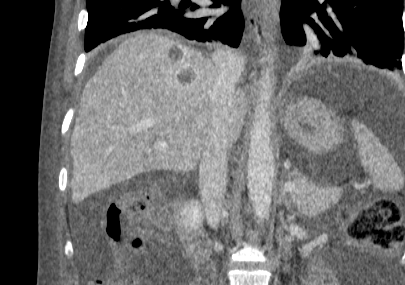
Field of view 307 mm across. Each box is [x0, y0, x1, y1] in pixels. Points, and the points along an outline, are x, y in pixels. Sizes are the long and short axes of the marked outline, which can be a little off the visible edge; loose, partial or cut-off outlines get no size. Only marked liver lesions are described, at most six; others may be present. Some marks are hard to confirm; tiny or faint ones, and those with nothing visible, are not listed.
CT of the liver, portal venous phase, coronal reconstruction, abdominal window (level 60, width 360 HU).
On this image: Two marked liver lesions are seen on this plane. (1) Rounded poorly enhancing, hypoattenuating lesion, 13 by 12 mm, in the right hepatic lobe, outline 185,69 192,70 194,75 192,81 188,83 183,83 178,79 178,75 182,70. (2) Rounded hypoattenuating lesion, 12 by 10 mm, in the right lobe, outline 172,46 177,46 181,51 180,57 177,60 172,60 169,57 169,50. Lesion 1's attenuation is about 50 HU; the adjacent liver is about 120 HU. It is well circumscribed.
Impression: Multiple liver lesions in the right lobe, up to 1.3 cm here.